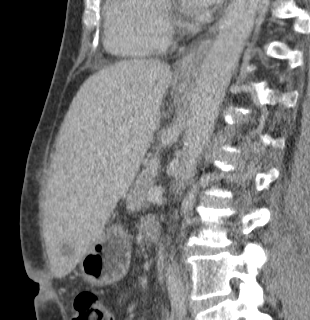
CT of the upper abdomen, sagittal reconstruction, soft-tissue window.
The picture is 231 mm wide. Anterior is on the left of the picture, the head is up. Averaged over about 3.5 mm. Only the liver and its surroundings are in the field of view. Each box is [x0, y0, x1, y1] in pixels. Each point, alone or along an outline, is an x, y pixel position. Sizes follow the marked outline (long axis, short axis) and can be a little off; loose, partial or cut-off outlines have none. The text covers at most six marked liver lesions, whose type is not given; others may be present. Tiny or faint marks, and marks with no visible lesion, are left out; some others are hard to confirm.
Description: Rounded hypoattenuating lesion in the liver, about 1.4 x 1.3 cm. It measures about 45 HU against about 90 HU in the liver around it. It lies within [58, 242, 75, 257].
Impression: Rounded hypoattenuating lesion, 1.4 cm, in the liver.